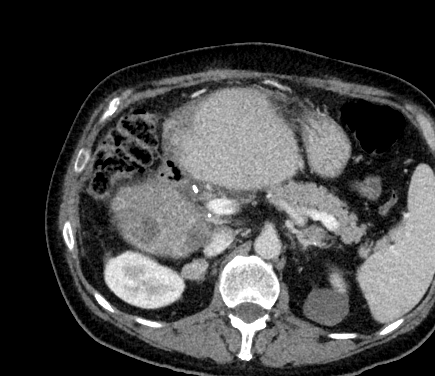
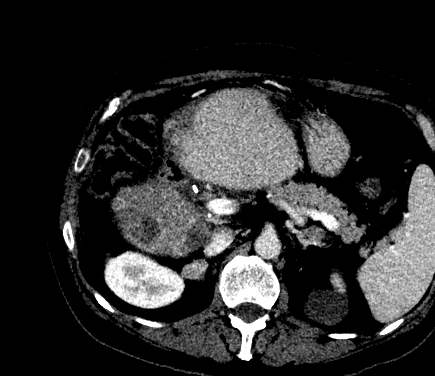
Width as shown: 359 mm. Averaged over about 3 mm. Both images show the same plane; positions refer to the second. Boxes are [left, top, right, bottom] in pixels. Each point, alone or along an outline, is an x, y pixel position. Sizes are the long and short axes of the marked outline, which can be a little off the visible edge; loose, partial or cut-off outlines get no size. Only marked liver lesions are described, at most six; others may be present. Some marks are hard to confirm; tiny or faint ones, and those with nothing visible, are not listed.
Portal venous abdominal CT, transverse slice, soft-tissue window, then liver window.
At least two marked liver lesions are seen on this slice. (1) Large lobulated hypoattenuating lesion mainly in the right lobe, at (149, 233). This slice passes near its lower end. (2) Hypoattenuating lesion, in the liver, at (177, 151). Lesion 1's attenuation is about 70 HU; the adjacent liver is about 95 HU. It enhances unevenly, from about 40 to 105 HU. Its outline is notched, as when neighboring lesions touch.